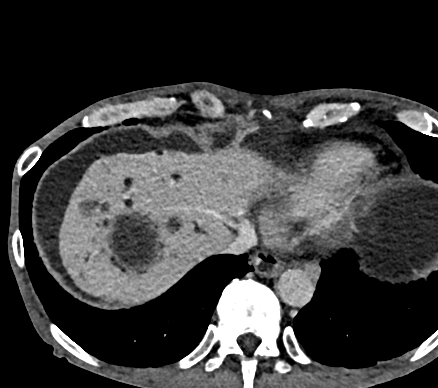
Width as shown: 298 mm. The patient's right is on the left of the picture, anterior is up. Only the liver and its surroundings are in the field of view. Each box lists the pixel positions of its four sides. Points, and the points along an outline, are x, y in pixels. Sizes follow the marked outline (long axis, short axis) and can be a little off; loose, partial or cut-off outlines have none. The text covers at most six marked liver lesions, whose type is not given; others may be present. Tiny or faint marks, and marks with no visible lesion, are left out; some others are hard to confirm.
Abdominal CT, portal venous phase, axial image, liver window, W 200 L 80.
This slice shows three marked areas that join into one lesion outside it. (1a) 41 by 39 mm hypoattenuating part in the right liver lobe, within left=108, top=212, right=163, bottom=271. (1b) Poorly enhancing, hypoattenuating part in the right hepatic lobe, at (88, 207). (1c) 10 by 10 mm hypoattenuating part in the liver, within left=167, top=217, right=180, bottom=231. Part 1a's attenuation is about 30 HU; the adjacent liver is about 95 HU.